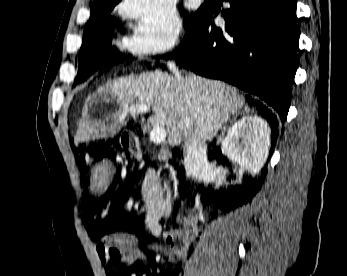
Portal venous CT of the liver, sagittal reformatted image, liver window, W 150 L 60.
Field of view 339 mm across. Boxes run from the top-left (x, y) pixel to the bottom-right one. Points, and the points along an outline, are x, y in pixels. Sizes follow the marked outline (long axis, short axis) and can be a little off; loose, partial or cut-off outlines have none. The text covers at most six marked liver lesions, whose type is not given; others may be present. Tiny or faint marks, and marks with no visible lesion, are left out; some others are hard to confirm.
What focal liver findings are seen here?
There is a hypoattenuating, poorly enhancing mass in the left lobe, measuring about 39 by 32 mm.
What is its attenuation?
Its attenuation is about 35 HU; the adjacent liver is about 70 HU.
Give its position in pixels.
Its edge follows 102,88 106,88 107,90 110,90 115,96 117,96 117,99 119,102 119,108 116,114 114,115 110,126 96,126 94,121 90,118 86,110 86,104 91,94 93,94 97,90 101,90.